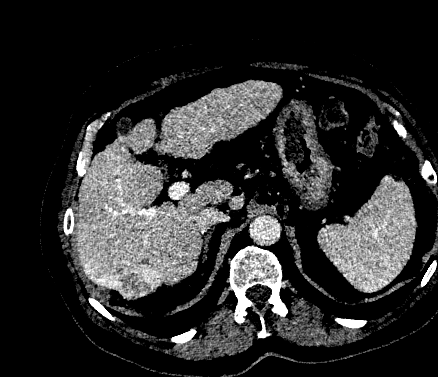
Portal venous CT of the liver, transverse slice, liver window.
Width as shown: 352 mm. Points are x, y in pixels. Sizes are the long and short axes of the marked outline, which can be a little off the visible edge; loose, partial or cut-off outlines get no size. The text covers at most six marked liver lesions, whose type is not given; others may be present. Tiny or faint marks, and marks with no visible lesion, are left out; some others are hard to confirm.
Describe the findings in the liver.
A hypoattenuating lesion is seen in the right liver lobe, toward the back. It is larger on the slices above.
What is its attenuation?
It measures about 90 HU against about 115 HU in the liver around it.
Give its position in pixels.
Position: (129, 286).